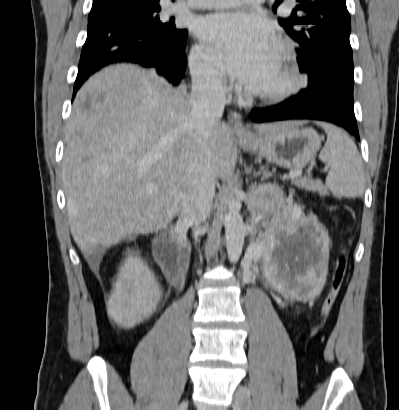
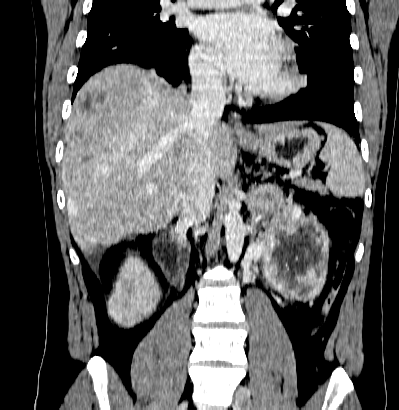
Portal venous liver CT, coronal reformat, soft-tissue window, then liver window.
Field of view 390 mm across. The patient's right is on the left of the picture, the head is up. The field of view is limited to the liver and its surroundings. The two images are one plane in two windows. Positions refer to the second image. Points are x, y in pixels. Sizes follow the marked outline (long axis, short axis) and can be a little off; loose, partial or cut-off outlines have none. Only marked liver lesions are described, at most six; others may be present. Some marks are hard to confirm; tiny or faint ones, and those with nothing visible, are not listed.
- Findings: This plane shows at least two marked liver lesions. (1) Large lobulated nearly isoattenuating mass lesion in the right liver lobe, at (110, 116). (2) Slightly hypoattenuating focal lesion in the liver, at (187, 145).
- Appearance: Lesion 1 measures about 80 HU against about 85 HU in the liver around it. It could be a cluster of lesions or two adjacent lesions that have merged.
- Impression: Multiple liver lesions.